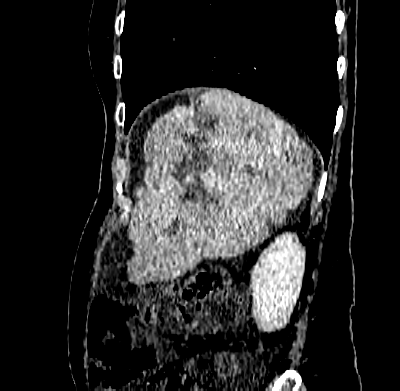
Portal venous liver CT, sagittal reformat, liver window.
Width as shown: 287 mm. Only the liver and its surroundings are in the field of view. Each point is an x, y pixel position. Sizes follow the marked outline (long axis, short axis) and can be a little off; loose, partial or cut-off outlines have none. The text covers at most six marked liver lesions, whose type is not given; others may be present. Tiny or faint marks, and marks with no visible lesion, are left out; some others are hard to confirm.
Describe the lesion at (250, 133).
Hypoattenuating focal lesion in the right hepatic lobe. This plane passes near its edge.
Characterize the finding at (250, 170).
Hypoattenuating lesion in the right lobe, about 0.7 cm. At this size it is too small to characterize.
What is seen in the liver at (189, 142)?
Large hypoattenuating mass lesion in the right liver lobe. It measures about 70 HU against about 95 HU in the liver around it. It is partially enhancing, ranging from about 35 to 100 HU. Its outline is notched, as when neighboring lesions touch.